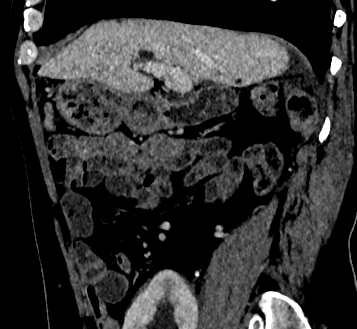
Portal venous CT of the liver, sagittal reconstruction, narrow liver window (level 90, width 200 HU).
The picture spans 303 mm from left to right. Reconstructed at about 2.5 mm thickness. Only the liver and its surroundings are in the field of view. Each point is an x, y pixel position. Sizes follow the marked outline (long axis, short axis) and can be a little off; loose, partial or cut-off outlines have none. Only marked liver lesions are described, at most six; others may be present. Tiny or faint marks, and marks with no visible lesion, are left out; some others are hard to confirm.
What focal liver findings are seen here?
Three marked liver lesions are seen on this plane. (1) 1.6 x 1.0 cm ovoid hypoattenuating lesion in the liver, at (143, 55). (2) 0.6 cm hypoattenuating focal lesion in the right liver lobe, at (238, 81). (3) Hypoattenuating lesion, 0.5 x 0.3 cm, in the liver, at (119, 20). Lesions 2 and 3 are too small to characterize.
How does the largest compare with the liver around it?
Lesion 1 is hypoattenuating to the liver parenchyma by about 90 HU (15 versus 105 HU). It is well defined.